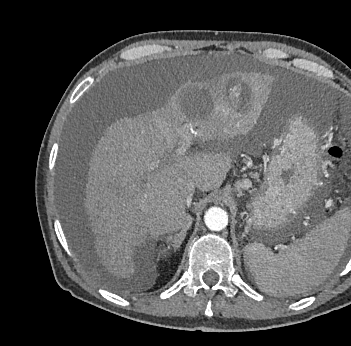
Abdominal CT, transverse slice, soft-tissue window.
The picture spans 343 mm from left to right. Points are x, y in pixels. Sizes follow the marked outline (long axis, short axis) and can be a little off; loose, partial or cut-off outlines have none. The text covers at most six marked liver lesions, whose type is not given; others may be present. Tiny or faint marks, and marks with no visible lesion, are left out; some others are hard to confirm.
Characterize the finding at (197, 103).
Rounded hypoattenuating focal lesion in the left hepatic lobe, about 3.8 x 3.3 cm. It measures about 20 HU against about 50 HU in the liver around it.
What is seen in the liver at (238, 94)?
Ovoid hypoattenuating lesion in the left hepatic lobe, about 3.6 x 2.7 cm. Its attenuation is about 30 HU; the adjacent liver is about 60 HU. Its attenuation is heterogeneous, from about 5 to 80 HU.